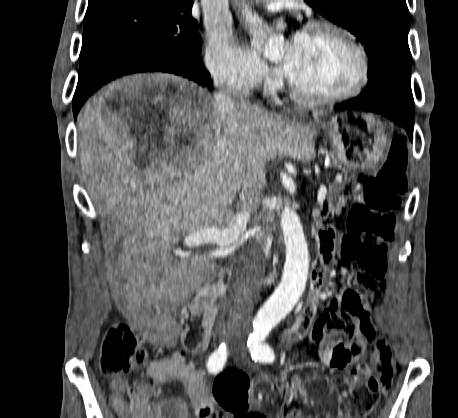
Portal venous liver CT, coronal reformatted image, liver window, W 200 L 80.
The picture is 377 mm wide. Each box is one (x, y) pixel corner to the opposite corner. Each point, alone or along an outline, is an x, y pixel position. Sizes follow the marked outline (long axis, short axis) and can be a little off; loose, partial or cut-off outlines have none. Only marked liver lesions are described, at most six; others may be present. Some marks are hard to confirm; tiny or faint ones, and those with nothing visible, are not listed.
- Findings: This plane shows a hypoattenuating mass mainly in the right lobe, about 10.2 x 8.4 cm.
- Appearance: It measures about 60 HU against about 90 HU in the liver around it. It is partially enhancing, ranging from about 30 to 90 HU.
- Position: (102, 73) to (219, 179).
- Impression: Hypoattenuating mass mainly in the right lobe, up to 10.2 cm here.